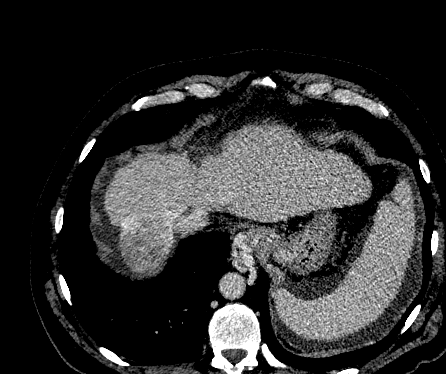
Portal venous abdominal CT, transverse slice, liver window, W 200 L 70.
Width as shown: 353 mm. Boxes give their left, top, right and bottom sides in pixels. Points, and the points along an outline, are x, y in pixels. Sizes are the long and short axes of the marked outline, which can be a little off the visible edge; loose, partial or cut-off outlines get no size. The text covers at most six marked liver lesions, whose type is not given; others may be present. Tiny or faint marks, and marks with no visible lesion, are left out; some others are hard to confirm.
Description: This slice shows a round hypoattenuating lesion mainly in the right lobe, about 41 x 38 mm. It is hypoattenuating to the liver parenchyma by about 20 HU (70 versus 90 HU). Outline: (139, 219) (151, 219) (159, 221) (164, 226) (167, 232) (167, 240) (165, 243) (166, 253) (164, 258) (160, 262) (147, 267) (136, 267) (130, 264) (125, 259) (121, 251) (121, 239) (125, 233) (126, 228) (129, 224).
Summary: Round hypoattenuating lesion mainly in the right lobe, up to 4.1 cm here.